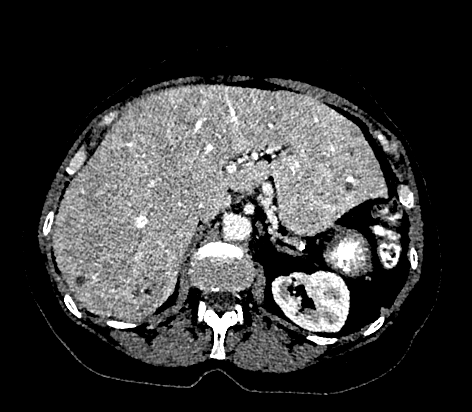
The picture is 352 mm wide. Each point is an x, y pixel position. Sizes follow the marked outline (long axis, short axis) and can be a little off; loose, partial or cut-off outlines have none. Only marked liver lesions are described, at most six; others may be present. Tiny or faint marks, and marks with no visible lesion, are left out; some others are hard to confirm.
CT of the liver, portal venous phase, axial slice, liver window.
- Findings: At least three marked liver lesions are seen on this slice. (1) Faintly hypoattenuating focal lesion, in the right hepatic lobe, toward the back, at (151, 286). (2) Hypoattenuating lesion, 8 mm, in the right liver lobe, toward the back, at (80, 280). (3) 7 mm hypoattenuating focal lesion in the left liver lobe, at (348, 186). At this size, lesion 2 is too small to characterize.
- Appearance: Lesion 1's attenuation is about 85 HU; the adjacent liver is about 100 HU.
- Impression: Multiple liver lesions in both lobes. All are hypoattenuating to the liver.